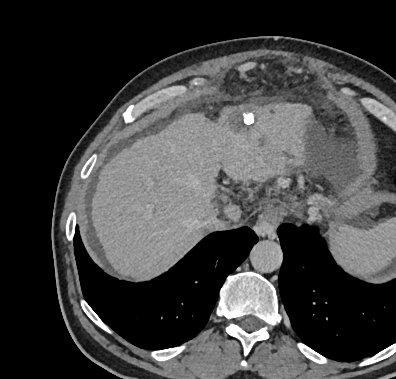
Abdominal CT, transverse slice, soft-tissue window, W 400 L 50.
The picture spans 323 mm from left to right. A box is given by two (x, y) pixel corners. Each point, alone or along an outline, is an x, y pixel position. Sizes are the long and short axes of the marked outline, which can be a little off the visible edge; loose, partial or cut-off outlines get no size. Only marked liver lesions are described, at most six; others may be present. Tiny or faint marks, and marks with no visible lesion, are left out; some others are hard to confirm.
Description: At least two marked liver lesions are seen on this slice. (1) Rounded heterogeneous lesion, 24 x 21 mm, in the liver, outline (240, 107) (250, 108) (253, 111) (255, 117) (251, 127) (244, 132) (234, 131) (227, 122) (227, 117) (229, 112) (232, 109). (2) Hypoattenuating focal lesion, 8 mm, in the liver, outline (261, 138) (265, 139) (265, 144) (263, 146) (260, 146) (258, 142) (259, 139). Lesion 1 contains markedly hyperattenuating material (over 1000 HU) at (248, 120).
Impression: Multiple liver lesions, up to 2.4 cm here.